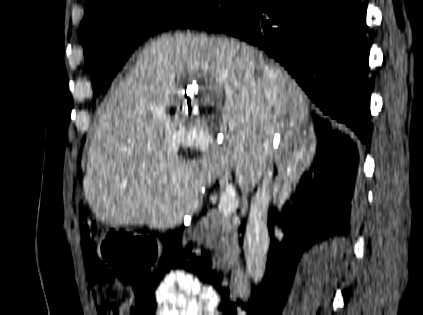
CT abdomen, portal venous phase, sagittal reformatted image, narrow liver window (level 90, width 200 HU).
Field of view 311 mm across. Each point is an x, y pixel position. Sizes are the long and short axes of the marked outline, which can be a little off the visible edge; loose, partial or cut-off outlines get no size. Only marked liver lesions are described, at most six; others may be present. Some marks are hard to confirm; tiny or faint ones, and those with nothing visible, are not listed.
On this image: This plane shows at least two marked areas that join into one lesion outside it. (1a) Heterogeneous part, in the liver, at (204, 91). (1b) Hypoattenuating part in the liver, at (179, 98). Part 1a may consist of adjoining lesions. It contains markedly hyperattenuating material (over 1000 HU).